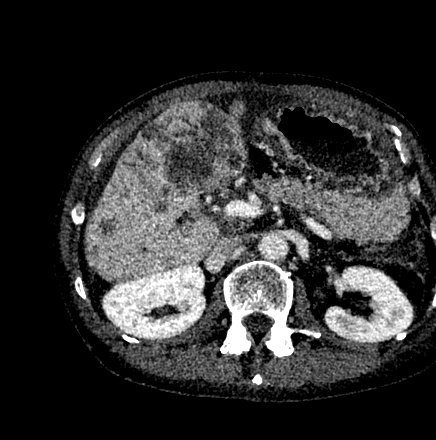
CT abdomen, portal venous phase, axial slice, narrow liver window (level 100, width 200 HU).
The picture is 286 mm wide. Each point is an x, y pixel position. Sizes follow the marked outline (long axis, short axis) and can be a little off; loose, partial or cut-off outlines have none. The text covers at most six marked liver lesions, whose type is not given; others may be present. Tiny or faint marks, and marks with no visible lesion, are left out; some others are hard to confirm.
Findings: This slice shows two marked areas that join into one lesion outside it. (1a) Large lobulated hypoattenuating part, in the liver, at (198, 145). (1b) 1.1 x 1.0 cm round hypoattenuating part in the right liver lobe, at (107, 227). Part 1a is hypoattenuating to the liver parenchyma by about 45 HU (65 versus 110 HU). It is partially enhancing, ranging from about 35 to 110 HU. Its outline is notched, as when neighboring lesions touch.